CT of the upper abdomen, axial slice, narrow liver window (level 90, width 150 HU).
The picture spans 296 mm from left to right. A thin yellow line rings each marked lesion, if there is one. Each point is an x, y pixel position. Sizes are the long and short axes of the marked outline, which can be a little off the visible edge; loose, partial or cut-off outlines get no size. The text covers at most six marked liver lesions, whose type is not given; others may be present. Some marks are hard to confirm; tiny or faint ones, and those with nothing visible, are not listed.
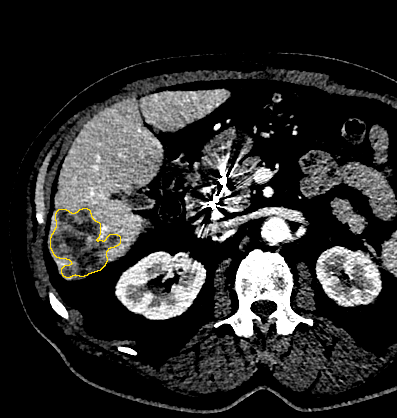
On this image: There is a lobulated hypoattenuating lesion in the right liver lobe, subcapsular, measuring about 5.4 x 5.0 cm overall. Its attenuation is about 55 HU; the adjacent liver is about 105 HU. It is heterogeneous, ranging from about 25 to 85 HU. Its outline is notched, as when neighboring lesions touch.
Impression: Lobulated hypoattenuating lesion, 5.4 cm, in the right liver lobe.